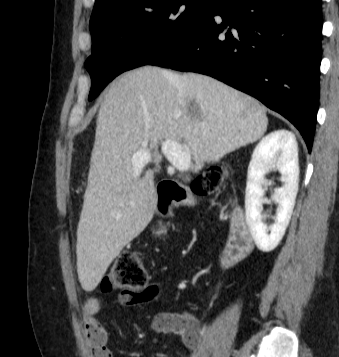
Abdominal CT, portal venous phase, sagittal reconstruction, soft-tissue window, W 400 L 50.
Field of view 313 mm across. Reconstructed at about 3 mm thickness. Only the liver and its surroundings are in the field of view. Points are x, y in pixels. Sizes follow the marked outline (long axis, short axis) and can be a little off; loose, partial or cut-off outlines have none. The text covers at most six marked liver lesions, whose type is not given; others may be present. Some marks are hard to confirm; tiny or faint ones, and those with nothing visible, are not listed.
Two marked liver lesions are seen on this plane. (1) Hypoattenuating lesion in the right hepatic lobe, posteriorly, subcapsular, at (249, 105). (2) Ovoid hypoattenuating, poorly enhancing focal lesion, 20 by 14 mm, in the right hepatic lobe, at (193, 109). Lesion 1's attenuation is about 95 HU; the adjacent liver is about 120 HU.